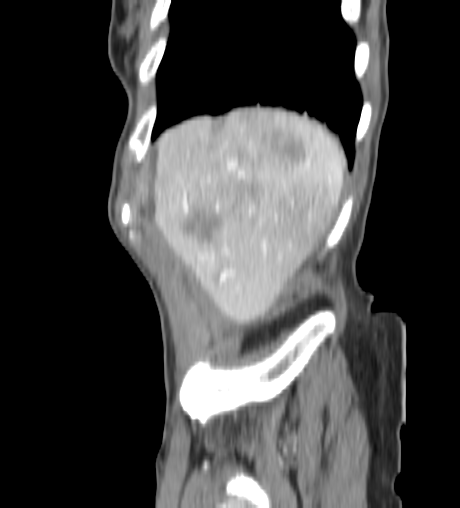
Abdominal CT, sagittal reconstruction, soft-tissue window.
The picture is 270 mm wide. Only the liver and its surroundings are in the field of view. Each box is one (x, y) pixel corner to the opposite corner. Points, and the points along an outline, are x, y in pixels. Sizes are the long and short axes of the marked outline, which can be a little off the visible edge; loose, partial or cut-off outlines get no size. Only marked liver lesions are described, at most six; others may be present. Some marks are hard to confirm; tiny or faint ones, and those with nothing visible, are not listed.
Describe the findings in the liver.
This plane shows two marked liver lesions. (1) Rounded hypoattenuating focal lesion, 25 x 24 mm, in the right liver lobe, within (182, 205) to (220, 242). (2) Hypoattenuating focal lesion in the right liver lobe, at (288, 149). Only its margin lies in this plane.
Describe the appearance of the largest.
Lesion 1 is hypoattenuating to the liver parenchyma by about 60 HU (75 versus 135 HU).